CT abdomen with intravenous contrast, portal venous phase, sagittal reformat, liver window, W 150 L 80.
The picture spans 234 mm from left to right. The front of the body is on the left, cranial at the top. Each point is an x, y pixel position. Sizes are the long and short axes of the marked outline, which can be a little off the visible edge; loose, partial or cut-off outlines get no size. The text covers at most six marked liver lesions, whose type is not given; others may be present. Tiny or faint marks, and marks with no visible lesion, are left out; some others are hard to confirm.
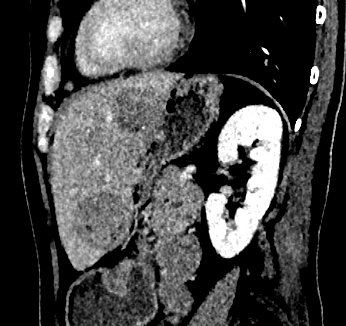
On this image: Two focal liver lesions are marked on this plane. (1) Round hypoattenuating lesion, 40 by 38 mm, in the left hepatic lobe, at (102, 220). (2) 35 by 31 mm round hypoattenuating mass in the left hepatic lobe, at (136, 110). Lesion 1 is hypoattenuating to the liver parenchyma by about 20 HU (75 versus 95 HU).
IMPRESSION: Two liver lesions in the left lobe, the largest 4.0 cm on this plane.